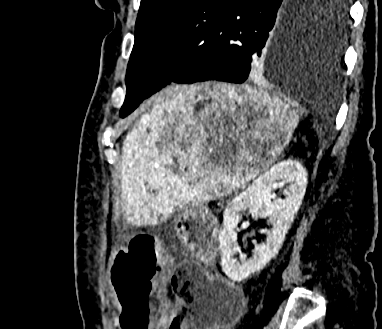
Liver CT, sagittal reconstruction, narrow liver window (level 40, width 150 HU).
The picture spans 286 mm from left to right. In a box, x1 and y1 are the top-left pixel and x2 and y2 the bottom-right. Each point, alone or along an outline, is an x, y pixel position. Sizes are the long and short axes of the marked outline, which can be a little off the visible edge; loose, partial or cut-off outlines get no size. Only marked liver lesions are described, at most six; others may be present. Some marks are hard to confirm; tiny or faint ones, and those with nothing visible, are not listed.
- Findings: There is a hypoattenuating mass lesion mainly in the right lobe, measuring about 102 by 70 mm.
- Appearance: Its attenuation is about 45 HU; the adjacent liver is about 70 HU.
- Position: 212,83 228,89 255,89 272,115 280,109 287,112 287,138 276,149 269,166 246,176 236,172 210,179 198,179 191,167 187,167 182,175 175,174 168,167 170,156 162,154 157,144 163,112 189,89.
- Impression: Hypoattenuating mass lesion mainly in the right lobe, up to 10.2 cm here.